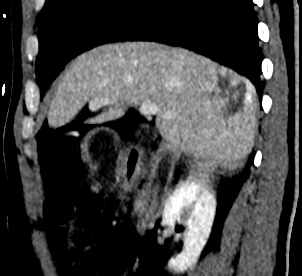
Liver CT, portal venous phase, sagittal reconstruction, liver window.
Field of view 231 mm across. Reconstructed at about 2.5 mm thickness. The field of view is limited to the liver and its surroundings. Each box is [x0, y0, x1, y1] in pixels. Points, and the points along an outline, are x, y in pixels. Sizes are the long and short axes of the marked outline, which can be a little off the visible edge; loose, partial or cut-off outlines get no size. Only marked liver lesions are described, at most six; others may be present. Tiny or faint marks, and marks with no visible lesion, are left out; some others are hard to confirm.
This plane shows a hypoattenuating mass in the right lobe, toward the back. It is hypoattenuating to the liver parenchyma by about 50 HU (65 versus 115 HU). It may consist of adjoining lesions. Position: (236, 91).